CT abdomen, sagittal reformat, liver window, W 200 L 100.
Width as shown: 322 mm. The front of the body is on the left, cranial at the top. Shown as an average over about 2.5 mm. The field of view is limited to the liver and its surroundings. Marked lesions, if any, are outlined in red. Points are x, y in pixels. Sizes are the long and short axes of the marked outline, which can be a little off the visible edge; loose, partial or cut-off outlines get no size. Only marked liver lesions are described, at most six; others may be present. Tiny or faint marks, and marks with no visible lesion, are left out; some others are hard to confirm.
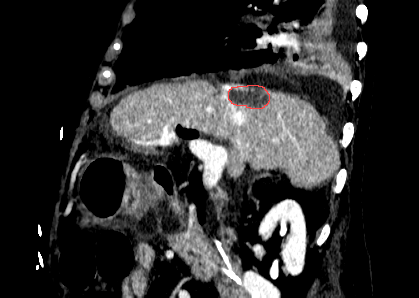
This plane shows an ovoid hypoattenuating lesion in the right hepatic lobe, about 3.1 x 1.7 cm. It measures about 60 HU against about 125 HU in the liver around it. It is well circumscribed.